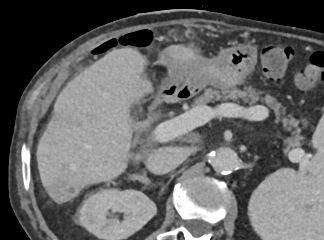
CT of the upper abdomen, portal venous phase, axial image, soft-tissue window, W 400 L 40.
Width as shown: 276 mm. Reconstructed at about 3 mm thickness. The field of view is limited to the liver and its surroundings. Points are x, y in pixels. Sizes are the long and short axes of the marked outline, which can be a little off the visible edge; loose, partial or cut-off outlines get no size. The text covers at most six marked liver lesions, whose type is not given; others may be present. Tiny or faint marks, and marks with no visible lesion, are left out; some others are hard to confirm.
Findings: Hypoattenuating focal lesion in the liver. Its attenuation is about 70 HU; the adjacent liver is about 90 HU. Position: (57, 188).
Impression: Hypoattenuating focal lesion in the liver on this slice.